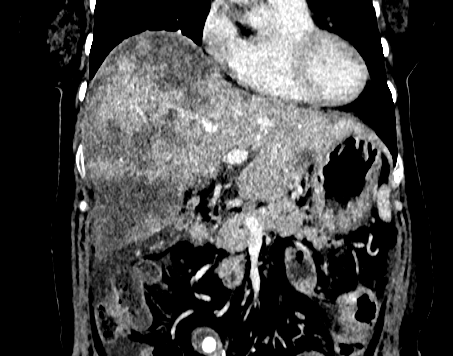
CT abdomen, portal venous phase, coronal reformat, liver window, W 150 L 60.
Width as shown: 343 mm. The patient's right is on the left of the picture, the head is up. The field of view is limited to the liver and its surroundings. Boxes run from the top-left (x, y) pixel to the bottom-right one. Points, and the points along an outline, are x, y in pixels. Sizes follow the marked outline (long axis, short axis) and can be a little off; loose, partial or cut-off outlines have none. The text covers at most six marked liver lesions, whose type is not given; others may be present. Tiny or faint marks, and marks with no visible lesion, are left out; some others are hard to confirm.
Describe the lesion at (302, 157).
Hypoattenuating lesion in the left hepatic lobe. It is hypoattenuating to the liver parenchyma by about 30 HU (55 versus 85 HU).
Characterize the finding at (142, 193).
Large hypoattenuating lesion mostly in the right hepatic lobe. Its attenuation is about 45 HU; the adjacent liver is about 70 HU. It could be a cluster of lesions or two adjacent lesions that have merged.
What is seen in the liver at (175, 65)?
Large lobulated poorly enhancing, hypoattenuating lesion in the liver, subcapsular. Its attenuation is about 45 HU; the adjacent liver is about 80 HU. It may consist of adjoining lesions.